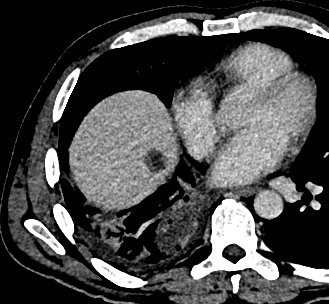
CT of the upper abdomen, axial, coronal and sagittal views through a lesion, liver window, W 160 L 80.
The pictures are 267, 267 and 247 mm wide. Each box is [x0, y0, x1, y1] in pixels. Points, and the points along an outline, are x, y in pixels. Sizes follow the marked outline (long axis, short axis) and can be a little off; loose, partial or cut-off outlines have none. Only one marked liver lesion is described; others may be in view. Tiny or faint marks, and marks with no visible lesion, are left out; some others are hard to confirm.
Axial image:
A round hypoattenuating focal lesion is seen in the right liver lobe; it measures about 2.0 x 1.8 cm on this slice. It measures about 35 HU against about 90 HU in the liver around it. Its edge follows 152,149 161,152 166,159 164,167 156,172 150,171 145,164 144,160 146,154.
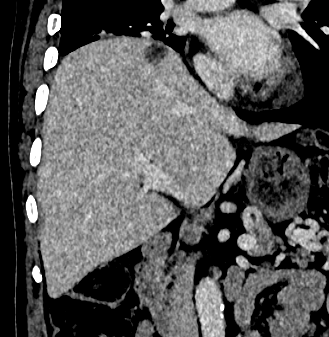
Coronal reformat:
1.9 x 1.7 cm. Its edge follows 152,43 158,43 166,49 165,56 157,63 150,63 147,61 145,57 144,53 145,48.
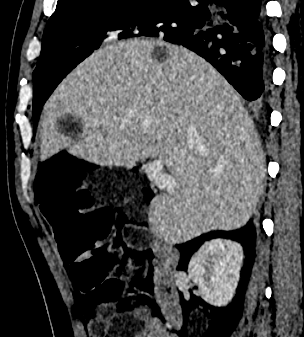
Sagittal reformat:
1.5 x 1.4 cm. Its edge follows 155,46 165,46 167,48 169,56 164,61 158,62 152,57 152,50.
IMPRESSION: The lesion has a longest axial diameter of 20 mm over all slices, spans 17 mm from top to bottom and holds about 2.9 mL.